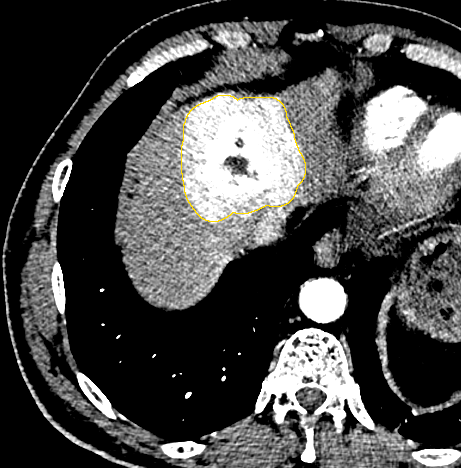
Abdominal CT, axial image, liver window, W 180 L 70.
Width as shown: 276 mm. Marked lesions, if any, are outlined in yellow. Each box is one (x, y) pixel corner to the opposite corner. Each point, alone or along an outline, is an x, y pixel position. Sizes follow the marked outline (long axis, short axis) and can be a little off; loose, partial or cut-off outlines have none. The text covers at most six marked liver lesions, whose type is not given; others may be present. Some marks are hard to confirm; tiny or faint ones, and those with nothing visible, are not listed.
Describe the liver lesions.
This slice shows a round hyperattenuating lesion in the liver, about 83 by 78 mm.
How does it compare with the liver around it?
It measures about 165 HU against about 80 HU in the liver around it. Its attenuation is heterogeneous.